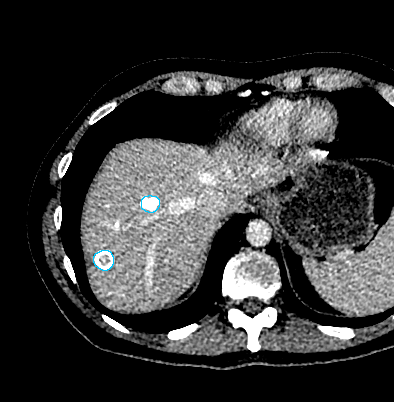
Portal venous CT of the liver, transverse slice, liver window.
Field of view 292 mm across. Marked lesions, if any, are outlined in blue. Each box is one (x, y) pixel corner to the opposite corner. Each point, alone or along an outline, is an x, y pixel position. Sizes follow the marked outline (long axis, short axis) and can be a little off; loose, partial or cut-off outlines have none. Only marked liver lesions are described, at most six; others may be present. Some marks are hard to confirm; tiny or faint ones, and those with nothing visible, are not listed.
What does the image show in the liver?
This slice shows two marked liver lesions. (1) 14 x 14 mm hyperattenuating lesion in the right hepatic lobe, toward the back, at (104, 260). (2) 13 x 12 mm round markedly hyperattenuating lesion in the right hepatic lobe, at (150, 204).
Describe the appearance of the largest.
Lesion 1 is hyperattenuating to the liver parenchyma by about 60 HU (160 versus 100 HU). A markedly hyperattenuating focus of over 300 HU lies within it at (104, 252).